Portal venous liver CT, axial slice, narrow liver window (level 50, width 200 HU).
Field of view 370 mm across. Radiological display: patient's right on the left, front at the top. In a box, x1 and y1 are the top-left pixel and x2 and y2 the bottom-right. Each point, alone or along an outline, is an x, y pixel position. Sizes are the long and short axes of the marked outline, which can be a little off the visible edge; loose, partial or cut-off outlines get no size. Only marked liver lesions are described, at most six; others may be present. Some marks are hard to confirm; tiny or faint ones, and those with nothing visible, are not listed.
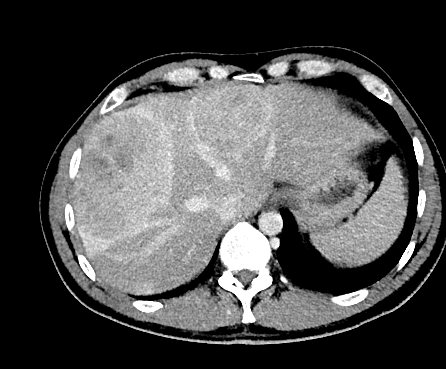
Findings: Two marked liver lesions are seen on this slice. (1) 115 x 75 mm ovoid nearly isoattenuating mass lesion mainly in the right lobe, outline 132,109 141,109 152,113 158,118 164,128 168,145 169,186 159,206 148,217 141,222 132,225 124,235 117,239 100,240 86,232 79,217 79,189 81,174 84,167 83,159 89,152 97,132 106,123 118,115. (2) Almost isoattenuating lesion, 62 x 53 mm, mainly in the left lobe, outline 243,90 252,90 259,93 260,101 265,113 265,117 244,148 225,154 219,153 206,142 203,141 199,136 195,124 197,104 202,99 215,97 224,92 234,92. Lesion 1's attenuation is about 85 HU; the adjacent liver is about 80 HU.
Summary: Multiple liver lesions in both lobes, up to 11.5 cm here.